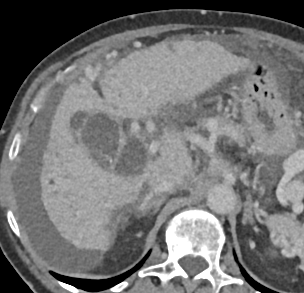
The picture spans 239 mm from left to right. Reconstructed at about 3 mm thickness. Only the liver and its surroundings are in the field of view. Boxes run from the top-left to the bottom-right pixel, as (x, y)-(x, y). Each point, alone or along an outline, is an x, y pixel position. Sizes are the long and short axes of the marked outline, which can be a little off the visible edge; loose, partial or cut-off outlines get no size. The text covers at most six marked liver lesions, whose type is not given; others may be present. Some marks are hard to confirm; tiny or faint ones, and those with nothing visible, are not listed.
Portal venous abdominal CT, axial image, abdominal window (level 40, width 400 HU).
{"findings": "Two marked liver lesions are seen on this slice. (1) Hypoattenuating focal lesion, 5 mm, in the right lobe, within (49, 179)-(54, 184). (2) Hypoattenuating lesion, 4 mm, in the left liver lobe, within (168, 44)-(171, 48). Both are too small to characterize.", "impression": "Multiple liver lesions in both lobes, up to 5 mm here."}